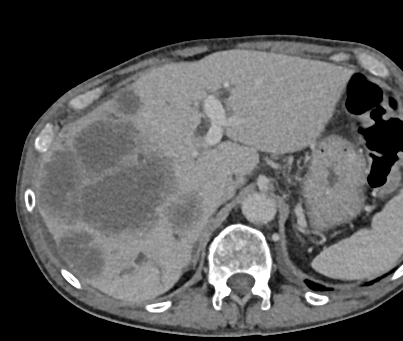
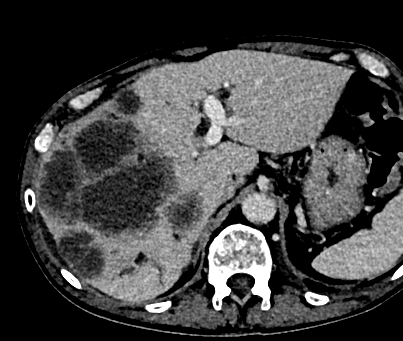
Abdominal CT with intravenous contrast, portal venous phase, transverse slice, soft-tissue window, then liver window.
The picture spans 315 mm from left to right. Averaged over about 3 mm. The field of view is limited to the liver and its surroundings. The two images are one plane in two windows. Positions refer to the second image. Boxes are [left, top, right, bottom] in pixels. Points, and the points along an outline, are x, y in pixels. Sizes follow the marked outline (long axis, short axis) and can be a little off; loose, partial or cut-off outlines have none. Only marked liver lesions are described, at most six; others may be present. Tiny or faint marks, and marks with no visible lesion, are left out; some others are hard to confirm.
This slice shows two marked areas that join into one lesion outside it. (1a) Poorly enhancing, hypoattenuating part, 132 x 115 mm overall, mostly in the right hepatic lobe, within [36, 88, 202, 234]. (1b) Oval poorly enhancing, hypoattenuating part, 42 x 29 mm, in the right lobe, posteriorly, within [57, 231, 104, 277]. Part 1a's attenuation is about 35 HU; the adjacent liver is about 85 HU. It may consist of adjoining lesions.